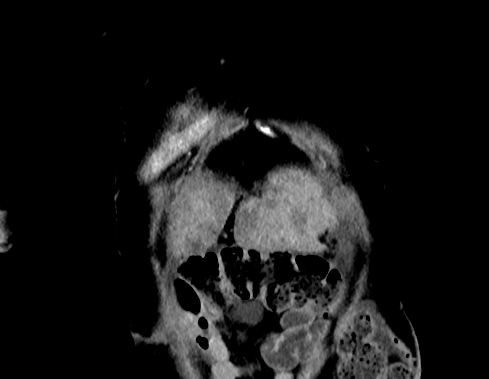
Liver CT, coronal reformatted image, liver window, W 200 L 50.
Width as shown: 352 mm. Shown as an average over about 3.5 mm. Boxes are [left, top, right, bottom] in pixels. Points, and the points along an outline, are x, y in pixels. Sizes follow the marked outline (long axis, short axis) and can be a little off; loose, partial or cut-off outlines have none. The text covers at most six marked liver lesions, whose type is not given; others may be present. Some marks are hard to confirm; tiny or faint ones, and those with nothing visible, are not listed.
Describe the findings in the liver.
This plane shows a hypoattenuating lesion in the left lobe. Only its margin lies in this plane.
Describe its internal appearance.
It is hypoattenuating to the liver parenchyma by about 20 HU (40 versus 60 HU).
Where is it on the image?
It lies at (269, 201).